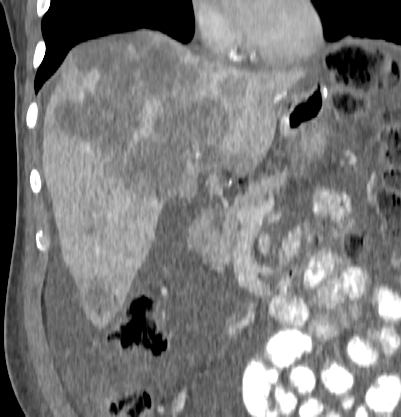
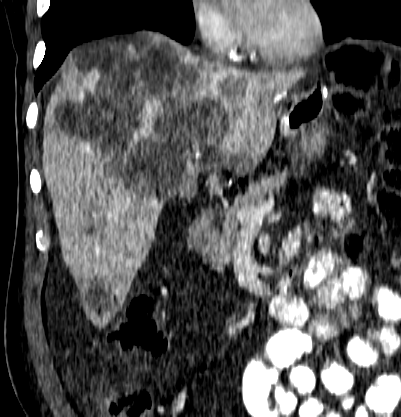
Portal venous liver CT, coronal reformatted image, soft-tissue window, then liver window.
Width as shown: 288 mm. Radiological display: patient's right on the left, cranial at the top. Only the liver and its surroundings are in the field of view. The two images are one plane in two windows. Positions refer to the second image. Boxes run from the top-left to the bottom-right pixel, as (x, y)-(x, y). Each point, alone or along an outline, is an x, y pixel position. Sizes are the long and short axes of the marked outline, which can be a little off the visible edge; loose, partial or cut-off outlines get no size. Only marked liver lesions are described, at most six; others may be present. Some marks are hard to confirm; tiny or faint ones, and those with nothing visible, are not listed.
This plane shows four marked areas, which belong to three liver lesions. (1a) Large hypoattenuating part in the liver, subcapsular, at (132, 68). (2) Poorly enhancing, hypoattenuating focal lesion in the right hepatic lobe, at (98, 297). This plane passes near its edge. (1b) Hypoattenuating part in the left hepatic lobe, at (240, 162). (3) Hypoattenuating focal lesion, 0.8 x 0.6 cm, in the right liver lobe, within (86, 225)-(94, 233). Part 1a's attenuation is about 50 HU; the adjacent liver is about 105 HU. It is partially enhancing, ranging from about 25 to 85 HU. It may consist of adjoining lesions.